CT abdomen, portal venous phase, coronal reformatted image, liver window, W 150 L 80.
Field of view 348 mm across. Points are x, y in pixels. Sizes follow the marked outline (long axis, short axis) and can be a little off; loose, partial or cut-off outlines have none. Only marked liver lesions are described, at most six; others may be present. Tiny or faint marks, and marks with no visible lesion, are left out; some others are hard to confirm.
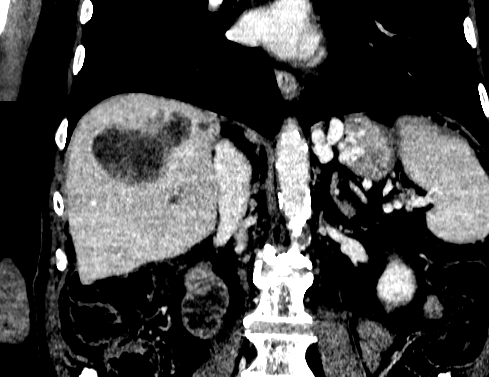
This plane shows two marked liver lesions. (1) Hypoattenuating mass, 73 by 44 mm, in the right liver lobe, at (131, 155). (2) Hypoattenuating lesion, in the right liver lobe, at (204, 124). This plane passes near its edge. Lesion 1 is hypoattenuating to the liver parenchyma by about 65 HU (40 versus 105 HU). It enhances only in part, measuring from about 20 to 75 HU.